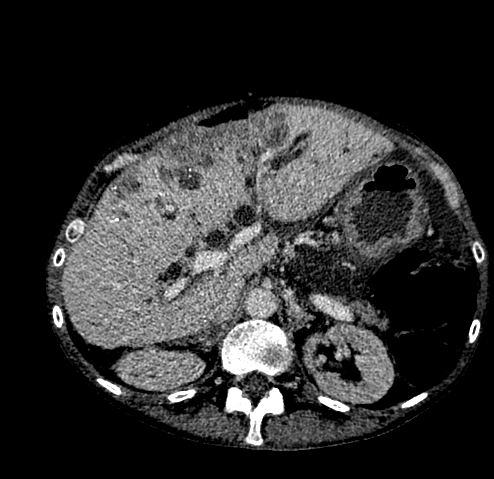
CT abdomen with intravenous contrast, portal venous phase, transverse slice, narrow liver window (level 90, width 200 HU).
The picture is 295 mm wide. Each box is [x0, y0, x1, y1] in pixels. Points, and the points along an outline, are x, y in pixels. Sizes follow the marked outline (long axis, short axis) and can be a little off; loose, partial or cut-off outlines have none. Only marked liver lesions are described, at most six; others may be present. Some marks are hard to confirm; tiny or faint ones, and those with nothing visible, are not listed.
Description: Two focal liver lesions are marked on this slice. (1) Large hypoattenuating mass lesion, mostly in the left hepatic lobe, abutting the liver capsule, at (187, 152). (2) Hypoattenuating focal lesion, 17 by 12 mm, in the liver, within [113, 175, 140, 199]. Lesion 1 measures about 75 HU against about 105 HU in the liver around it. It could be a cluster of lesions or two adjacent lesions that have merged.
IMPRESSION: Multiple liver lesions.